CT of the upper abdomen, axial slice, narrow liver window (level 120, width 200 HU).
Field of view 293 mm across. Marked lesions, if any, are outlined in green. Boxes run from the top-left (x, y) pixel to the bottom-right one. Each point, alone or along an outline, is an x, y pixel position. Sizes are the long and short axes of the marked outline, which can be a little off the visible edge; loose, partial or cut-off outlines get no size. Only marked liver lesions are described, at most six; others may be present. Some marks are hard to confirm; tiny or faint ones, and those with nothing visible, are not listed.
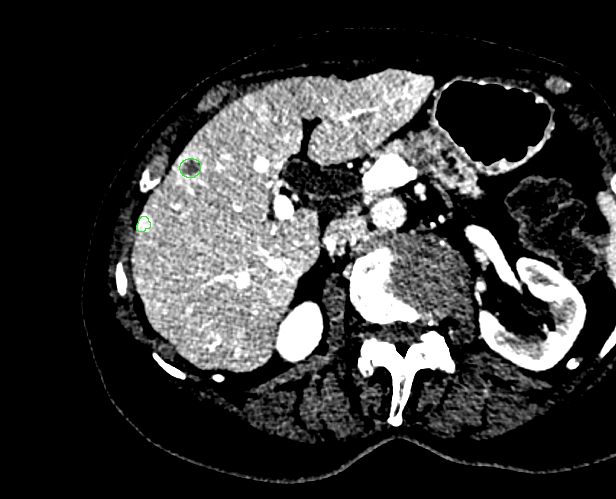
Description: Two focal liver lesions are marked on this slice. (1) Round hypoattenuating focal lesion, 1.0 x 0.8 cm, in the right lobe, at (190, 168). (2) Hyperattenuating lesion, 0.7 cm, in the right liver lobe, abutting the liver capsule, at (143, 223). Lesion 1 is hypoattenuating to the liver parenchyma by about 75 HU (80 versus 155 HU). It is well circumscribed.
Conclusion: Two liver lesions in the right lobe, the largest 1.0 cm on this slice.